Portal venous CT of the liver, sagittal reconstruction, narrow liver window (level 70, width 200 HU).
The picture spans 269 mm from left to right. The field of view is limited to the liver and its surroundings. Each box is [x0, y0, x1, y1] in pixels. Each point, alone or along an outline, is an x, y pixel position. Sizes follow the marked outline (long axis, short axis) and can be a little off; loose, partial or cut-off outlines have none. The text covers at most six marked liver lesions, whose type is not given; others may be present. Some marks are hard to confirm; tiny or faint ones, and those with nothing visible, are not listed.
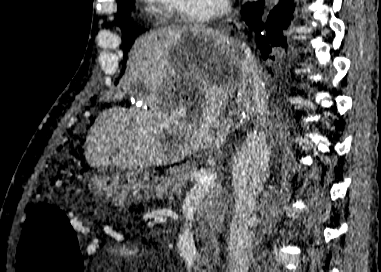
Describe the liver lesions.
There are three marked areas on this plane; they are parts of two liver lesions. (1a) Lobulated hypoattenuating, poorly enhancing part, 6.9 x 6.0 cm overall, in the liver, within [155, 30, 241, 126]. (1b) Hypoattenuating, poorly enhancing part, in the left lobe, at (170, 140). (2) Ovoid poorly enhancing, hypoattenuating lesion, 1.7 x 1.3 cm, in the left hepatic lobe, within [129, 78, 150, 99].
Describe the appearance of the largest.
Part 1a is hypoattenuating to the liver parenchyma by about 40 HU (40 versus 80 HU). It may consist of adjoining lesions.